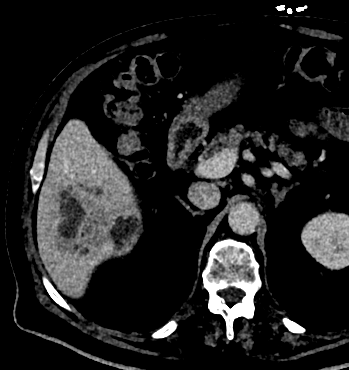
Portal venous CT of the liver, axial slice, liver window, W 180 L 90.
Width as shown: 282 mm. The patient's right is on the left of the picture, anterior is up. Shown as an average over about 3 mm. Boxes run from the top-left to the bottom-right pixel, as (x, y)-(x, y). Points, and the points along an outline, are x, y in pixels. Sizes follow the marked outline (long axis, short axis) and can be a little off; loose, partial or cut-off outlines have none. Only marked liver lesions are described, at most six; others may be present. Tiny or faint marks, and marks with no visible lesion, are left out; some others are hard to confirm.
FINDINGS: There is a hypoattenuating lesion in the right lobe, measuring about 73 x 56 mm overall. Its attenuation is about 65 HU; the adjacent liver is about 95 HU. It enhances only in part, measuring from about 20 to 90 HU. It could be a cluster of lesions or two adjacent lesions that have merged. Its outline runs through (79, 184) (88, 188) (100, 188) (102, 194) (96, 199) (96, 202) (102, 207) (118, 215) (132, 214) (139, 220) (140, 230) (131, 245) (119, 252) (114, 249) (112, 244) (105, 243) (84, 254) (58, 248) (56, 244) (59, 222) (57, 197) (62, 190).
IMPRESSION: Hypoattenuating lesion, 7.3 cm, in the right lobe.